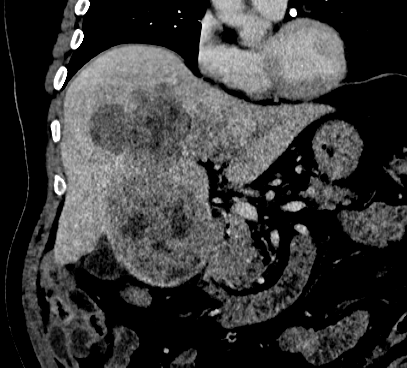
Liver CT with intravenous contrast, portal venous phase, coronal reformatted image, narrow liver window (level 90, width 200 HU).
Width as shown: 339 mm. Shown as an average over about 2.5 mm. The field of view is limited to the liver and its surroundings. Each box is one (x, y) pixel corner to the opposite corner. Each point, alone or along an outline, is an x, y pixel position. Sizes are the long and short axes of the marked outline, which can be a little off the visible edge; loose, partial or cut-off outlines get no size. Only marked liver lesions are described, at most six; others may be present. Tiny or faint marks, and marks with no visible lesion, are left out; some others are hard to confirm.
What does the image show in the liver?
There is a large hypoattenuating mass mainly in the right lobe.
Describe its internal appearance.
It is hypoattenuating to the liver parenchyma by about 35 HU (60 versus 95 HU). It is partially enhancing, ranging from about 25 to 85 HU. It may consist of adjoining lesions.
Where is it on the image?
Location on the image: (157, 229).